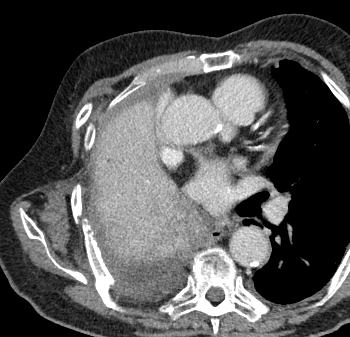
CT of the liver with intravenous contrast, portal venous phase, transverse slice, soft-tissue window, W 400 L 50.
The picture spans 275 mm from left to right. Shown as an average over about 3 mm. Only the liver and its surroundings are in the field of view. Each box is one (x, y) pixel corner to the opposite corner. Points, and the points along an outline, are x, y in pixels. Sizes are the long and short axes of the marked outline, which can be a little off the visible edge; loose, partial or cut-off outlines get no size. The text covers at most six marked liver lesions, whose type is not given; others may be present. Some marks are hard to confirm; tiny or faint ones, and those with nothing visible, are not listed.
{"findings": "A hypoattenuating focal lesion is seen in the liver.", "appearance": "It measures about 80 HU against about 115 HU in the liver around it.", "position": "(184, 204).", "impression": "Hypoattenuating focal lesion in the liver on this slice."}